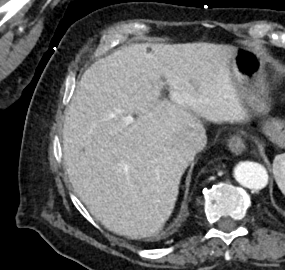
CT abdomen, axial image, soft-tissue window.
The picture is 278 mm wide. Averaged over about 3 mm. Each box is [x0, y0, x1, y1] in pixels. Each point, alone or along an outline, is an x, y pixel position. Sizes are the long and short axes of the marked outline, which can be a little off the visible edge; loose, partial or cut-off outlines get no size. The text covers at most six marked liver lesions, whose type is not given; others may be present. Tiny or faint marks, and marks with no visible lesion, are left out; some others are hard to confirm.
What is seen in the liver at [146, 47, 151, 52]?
Hypoattenuating lesion in the liver, about 6 mm. At this size it is too small to characterize.
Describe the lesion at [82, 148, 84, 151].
Hypoattenuating focal lesion in the right liver lobe, about 3 mm. It is too small to characterize.